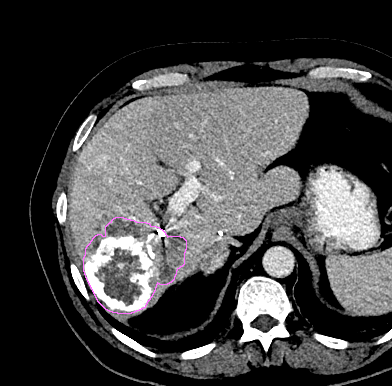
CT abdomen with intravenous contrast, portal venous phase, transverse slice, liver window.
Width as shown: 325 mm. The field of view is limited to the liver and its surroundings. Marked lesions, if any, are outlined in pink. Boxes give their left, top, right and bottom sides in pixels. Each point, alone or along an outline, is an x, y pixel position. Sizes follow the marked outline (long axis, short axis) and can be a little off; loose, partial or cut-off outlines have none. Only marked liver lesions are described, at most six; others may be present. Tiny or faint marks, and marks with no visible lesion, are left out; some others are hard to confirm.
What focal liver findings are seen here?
A heterogeneous mass lesion is seen in the right lobe; it measures about 8.7 x 7.0 cm on this slice.
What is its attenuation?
It contains markedly hyperattenuating material (over 300 HU) at (96, 286).